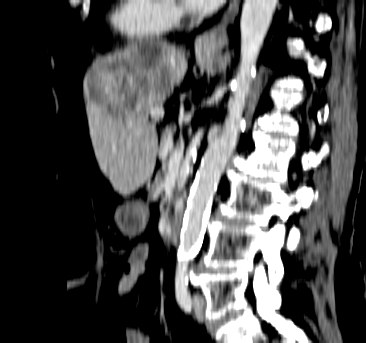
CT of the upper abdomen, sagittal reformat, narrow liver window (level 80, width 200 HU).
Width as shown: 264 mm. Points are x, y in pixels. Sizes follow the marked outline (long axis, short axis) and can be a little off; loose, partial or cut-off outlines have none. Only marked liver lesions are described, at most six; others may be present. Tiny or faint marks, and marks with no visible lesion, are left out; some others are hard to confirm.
{"findings": "This plane shows a lobulated hypoattenuating mass in the left liver lobe, subcapsular, about 66 x 45 mm overall.", "appearance": "Its attenuation is about 75 HU; the adjacent liver is about 100 HU. It may consist of adjoining lesions.", "impression": "Lobulated hypoattenuating mass, 6.6 cm, in the left liver lobe."}